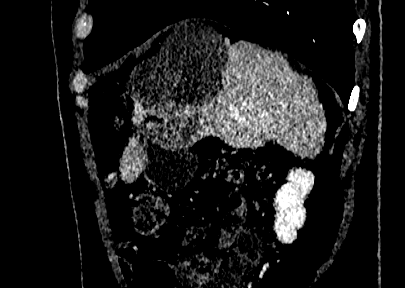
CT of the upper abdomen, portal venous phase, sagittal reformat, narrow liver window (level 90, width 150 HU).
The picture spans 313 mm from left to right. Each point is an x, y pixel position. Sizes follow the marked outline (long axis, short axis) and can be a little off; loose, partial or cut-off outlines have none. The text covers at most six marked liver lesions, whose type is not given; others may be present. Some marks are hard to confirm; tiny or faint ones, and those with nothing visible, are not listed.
This plane shows a hypoattenuating lesion in the right liver lobe, subcapsular, about 9.9 x 6.6 cm. It is hypoattenuating to the liver parenchyma by about 55 HU (40 versus 95 HU). It is partially enhancing, ranging from about 15 to 75 HU.